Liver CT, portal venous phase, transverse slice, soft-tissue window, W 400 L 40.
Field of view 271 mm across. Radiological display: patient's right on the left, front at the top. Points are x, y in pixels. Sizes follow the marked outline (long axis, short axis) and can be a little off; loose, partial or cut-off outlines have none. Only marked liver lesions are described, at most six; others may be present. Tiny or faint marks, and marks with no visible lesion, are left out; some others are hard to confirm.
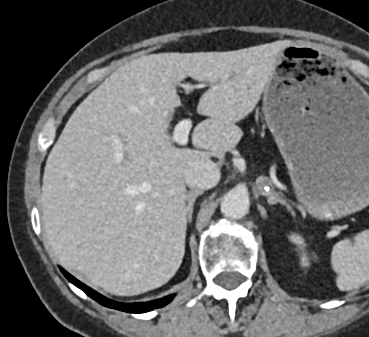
A hypoattenuating lesion is seen in the left hepatic lobe; it measures about 0.4 cm on this slice. At this size it is too small to characterize. Position: (248, 88).